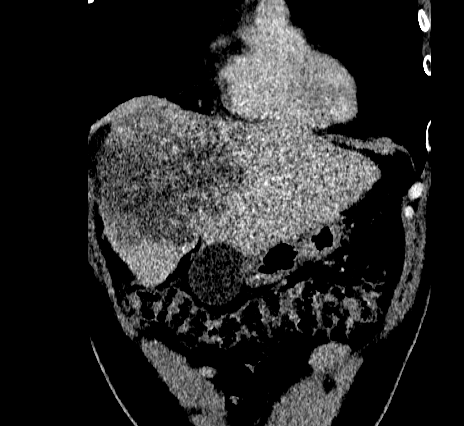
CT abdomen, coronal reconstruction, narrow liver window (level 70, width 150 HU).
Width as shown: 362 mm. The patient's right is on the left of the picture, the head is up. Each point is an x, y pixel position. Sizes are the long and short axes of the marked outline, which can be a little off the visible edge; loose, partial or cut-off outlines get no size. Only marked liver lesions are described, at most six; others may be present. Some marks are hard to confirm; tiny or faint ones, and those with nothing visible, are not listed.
Findings: This plane shows a large lobulated hypoattenuating lesion in the liver. It is hypoattenuating to the liver parenchyma by about 30 HU (45 versus 75 HU). Its outline is notched, as when neighboring lesions touch. It lies at (156, 201).
Impression: Large lobulated hypoattenuating lesion in the liver.